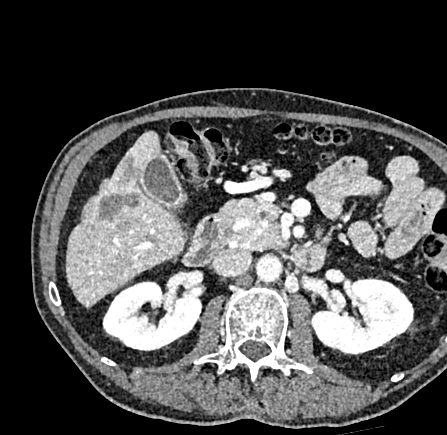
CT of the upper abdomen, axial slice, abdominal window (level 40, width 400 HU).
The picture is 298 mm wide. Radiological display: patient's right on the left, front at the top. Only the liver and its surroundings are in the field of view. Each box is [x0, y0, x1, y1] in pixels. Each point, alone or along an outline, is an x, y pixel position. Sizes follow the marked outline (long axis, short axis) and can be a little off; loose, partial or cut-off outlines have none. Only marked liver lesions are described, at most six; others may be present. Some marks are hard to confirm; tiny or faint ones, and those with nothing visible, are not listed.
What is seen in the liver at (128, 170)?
Hypoattenuating lesion in the right hepatic lobe. Its attenuation is about 90 HU; the adjacent liver is about 150 HU.
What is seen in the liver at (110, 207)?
Lobulated hypoattenuating focal lesion in the right liver lobe, about 29 by 15 mm overall. It is hypoattenuating to the liver parenchyma by about 80 HU (55 versus 135 HU). It could be a cluster of lesions or two adjacent lesions that have merged. It is well defined.